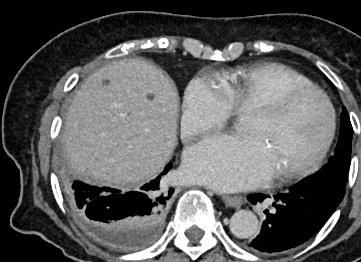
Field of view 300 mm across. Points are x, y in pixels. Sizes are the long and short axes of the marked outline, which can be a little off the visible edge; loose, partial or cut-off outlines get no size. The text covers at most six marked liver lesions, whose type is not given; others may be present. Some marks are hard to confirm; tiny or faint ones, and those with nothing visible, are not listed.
Abdominal CT with intravenous contrast, portal venous phase, axial slice, soft-tissue window.
- Findings: Two marked liver lesions are seen on this slice. (1) Hypoattenuating lesion, 0.6 cm, in the liver, at (149, 96). (2) Hypoattenuating focal lesion, in the liver, at (105, 82). It is larger on the slices below. Lesion 1 is too small to characterize.
- Impression: Multiple liver lesions, up to 6 mm here.